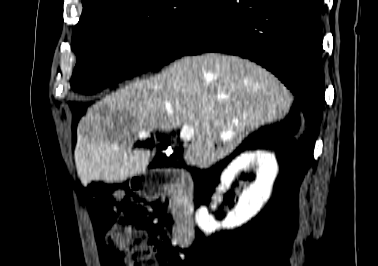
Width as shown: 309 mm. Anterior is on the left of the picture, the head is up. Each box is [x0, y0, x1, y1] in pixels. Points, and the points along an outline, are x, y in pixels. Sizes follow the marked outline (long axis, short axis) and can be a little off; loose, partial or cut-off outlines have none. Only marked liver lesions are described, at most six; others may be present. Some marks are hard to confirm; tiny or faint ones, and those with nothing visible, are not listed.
CT of the liver with intravenous contrast, portal venous phase, sagittal reformat, liver window, W 180 L 90.
On this image: Two focal liver lesions are marked on this plane. (1) Hypoattenuating lesion, 48 x 32 mm, in the liver, outline 101,104 121,107 134,116 137,134 132,143 127,146 122,143 106,143 105,140 99,143 93,137 84,137 81,134 81,122 91,119. (2) Hypoattenuating focal lesion, in the right lobe, at (220, 145). Lesion 1 measures about 90 HU against about 115 HU in the liver around it.
Summary: Multiple liver lesions, up to 4.8 cm here.